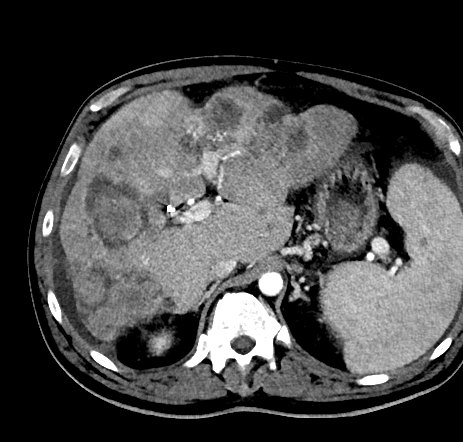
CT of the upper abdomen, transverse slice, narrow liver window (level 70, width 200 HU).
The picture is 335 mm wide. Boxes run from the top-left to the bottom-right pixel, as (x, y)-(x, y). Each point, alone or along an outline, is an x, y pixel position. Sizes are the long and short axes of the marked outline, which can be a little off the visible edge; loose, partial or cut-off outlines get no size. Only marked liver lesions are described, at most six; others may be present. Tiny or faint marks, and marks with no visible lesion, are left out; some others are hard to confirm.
Findings: This slice shows at least six marked areas, which belong to at least three liver lesions. (1a) Large slightly hypoattenuating part in the right lobe, at (104, 295). (1b) Large lobulated hypoattenuating part mostly in the right hepatic lobe, at (117, 213). (1c) Slightly hypoattenuating part in the left lobe, at (280, 138). (2) Hypoattenuating focal lesion, 2.8 x 2.6 cm, in the left lobe, outline (217, 97) (229, 98) (241, 109) (241, 117) (238, 124) (233, 129) (226, 131) (214, 130) (205, 121) (204, 112). (1d) Hypoattenuating part, in the right lobe, at (117, 153). (3) Hypoattenuating lesion in the liver, at (186, 145). Part 1a measures about 65 HU against about 80 HU in the liver around it.
Impression: Multiple liver lesions in both lobes. All are hypoattenuating to the liver.